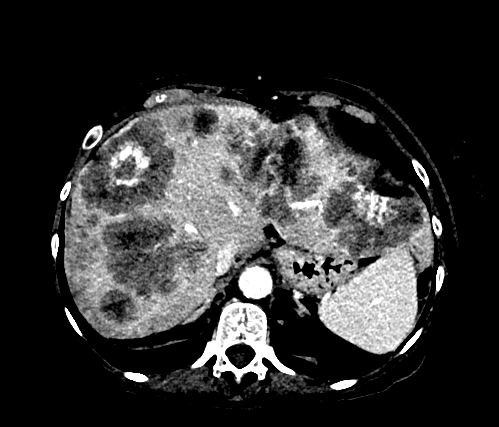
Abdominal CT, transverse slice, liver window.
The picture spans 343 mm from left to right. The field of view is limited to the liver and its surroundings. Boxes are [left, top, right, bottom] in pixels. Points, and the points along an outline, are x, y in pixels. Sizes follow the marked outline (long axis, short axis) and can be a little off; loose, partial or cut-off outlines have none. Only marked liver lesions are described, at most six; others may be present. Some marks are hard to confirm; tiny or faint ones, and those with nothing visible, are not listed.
- Findings: This slice shows six marked areas that join into one lesion outside it. (1a) Hypoattenuating part mostly in the right hepatic lobe, 122 x 73 mm overall, within [79, 121, 207, 297]. (1b) Large hypoattenuating part, in the left hepatic lobe, at (274, 177). (1c) Large heterogeneous part, in the left lobe, at (367, 209). (1d) 24 x 22 mm hypoattenuating part in the right liver lobe, toward the back, within [100, 289, 134, 320]. (1e) Oval hypoattenuating part, 25 x 19 mm, in the left hepatic lobe, within [182, 109, 217, 136]. (1f) Hypoattenuating part, 7 mm, in the left lobe, within [297, 119, 307, 127].
- Appearance: Part 1a is hypoattenuating to the liver parenchyma by about 45 HU (85 versus 130 HU). It is heterogeneous, ranging from about 60 to 145 HU. Its outline is notched, as when neighboring lesions touch.